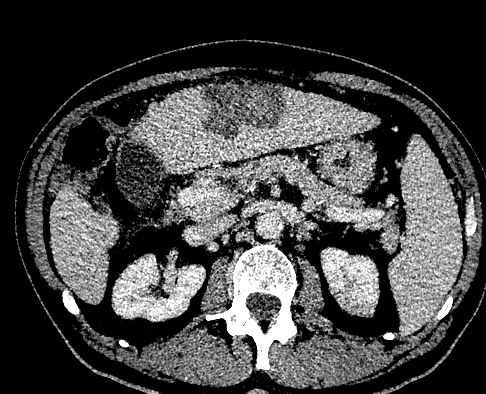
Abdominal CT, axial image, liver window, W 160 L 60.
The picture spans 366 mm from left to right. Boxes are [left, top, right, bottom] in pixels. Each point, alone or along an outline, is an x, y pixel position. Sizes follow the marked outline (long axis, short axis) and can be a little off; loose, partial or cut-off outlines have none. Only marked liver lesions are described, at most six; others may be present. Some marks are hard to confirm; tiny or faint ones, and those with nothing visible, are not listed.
FINDINGS: This slice shows a hypoattenuating mass in the left liver lobe, subcapsular, about 6.6 x 4.4 cm. It is hypoattenuating to the liver parenchyma by about 45 HU (40 versus 85 HU). It lies within [202, 78, 284, 138].
IMPRESSION: Hypoattenuating mass in the left liver lobe, 6.6 cm on this slice.